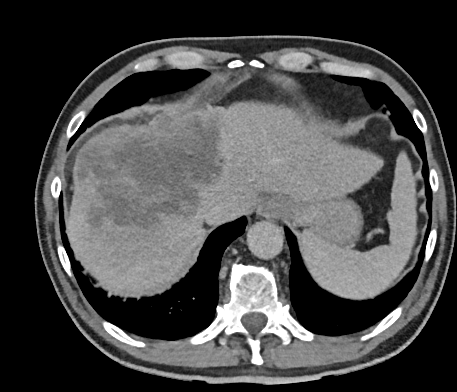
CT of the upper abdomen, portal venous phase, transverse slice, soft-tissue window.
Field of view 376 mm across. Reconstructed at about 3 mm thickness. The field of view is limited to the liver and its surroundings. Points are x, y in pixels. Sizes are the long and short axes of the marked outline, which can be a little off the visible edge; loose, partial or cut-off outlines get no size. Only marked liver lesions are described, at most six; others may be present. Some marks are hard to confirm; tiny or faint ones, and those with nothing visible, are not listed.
FINDINGS: A poorly enhancing, hypoattenuating mass is seen mostly in the right hepatic lobe; it measures about 138 x 95 mm on this slice. It measures about 40 HU against about 80 HU in the liver around it.
Impression: Poorly enhancing, hypoattenuating mass, 13.8 cm, mostly in the right hepatic lobe.